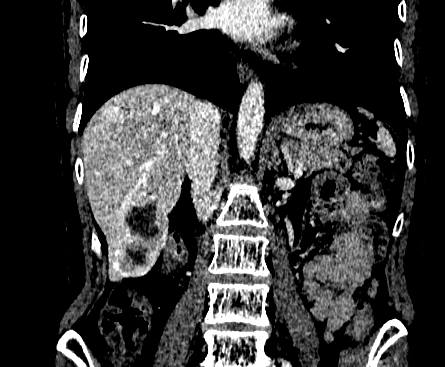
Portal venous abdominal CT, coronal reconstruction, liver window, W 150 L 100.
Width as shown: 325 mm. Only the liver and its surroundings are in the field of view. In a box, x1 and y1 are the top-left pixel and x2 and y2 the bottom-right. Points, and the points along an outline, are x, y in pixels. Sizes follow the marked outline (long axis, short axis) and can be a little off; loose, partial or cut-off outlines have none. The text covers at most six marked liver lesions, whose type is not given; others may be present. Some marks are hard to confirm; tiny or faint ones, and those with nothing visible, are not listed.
This plane shows a lobulated hypoattenuating lesion in the right liver lobe, abutting the liver capsule. It measures about 70 HU against about 120 HU in the liver around it. It is partially enhancing, ranging from about 25 to 125 HU. It may consist of adjoining lesions. It lies at (148, 227).